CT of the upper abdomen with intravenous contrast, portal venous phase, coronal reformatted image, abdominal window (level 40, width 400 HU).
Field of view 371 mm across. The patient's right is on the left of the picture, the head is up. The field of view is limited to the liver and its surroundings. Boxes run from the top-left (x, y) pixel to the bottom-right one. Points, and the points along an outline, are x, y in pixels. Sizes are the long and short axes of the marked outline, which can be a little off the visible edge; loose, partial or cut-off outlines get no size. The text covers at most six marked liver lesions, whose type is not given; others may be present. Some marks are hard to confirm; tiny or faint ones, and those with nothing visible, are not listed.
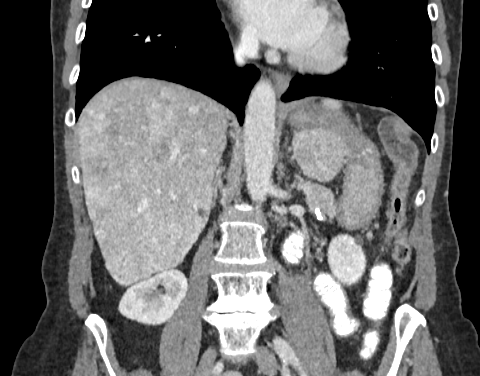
At least five marked liver lesions are seen on this plane. (1) Ovoid hypoattenuating lesion, 22 by 16 mm, in the right liver lobe, outline 159,137 170,138 172,145 172,150 169,157 163,162 157,162 152,158 152,146. (2) Hypoattenuating lesion, in the right liver lobe, at (98, 168). This plane passes near its edge. (3) Hypoattenuating lesion in the right lobe, at (113, 130). (4) Hypoattenuating lesion, in the right lobe, at (187, 145). (5) Hypoattenuating lesion in the liver, at (201, 212). Only its margin lies in this plane. Lesion 1 is hypoattenuating to the liver parenchyma by about 25 HU (90 versus 115 HU).